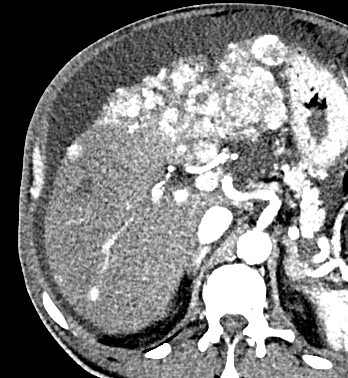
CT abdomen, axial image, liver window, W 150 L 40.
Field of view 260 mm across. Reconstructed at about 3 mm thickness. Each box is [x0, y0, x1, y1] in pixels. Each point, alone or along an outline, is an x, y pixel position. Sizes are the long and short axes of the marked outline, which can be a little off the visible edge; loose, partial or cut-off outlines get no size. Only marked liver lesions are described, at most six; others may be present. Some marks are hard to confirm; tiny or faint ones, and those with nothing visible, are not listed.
Description: Five marked liver lesions are seen on this slice. (1) Large hyperattenuating lesion mostly in the left hepatic lobe, at (230, 100). (2) 13 by 12 mm rounded hypoattenuating lesion in the right liver lobe, within [78, 179, 93, 193]. (3) Hyperattenuating lesion, 13 by 10 mm, in the right lobe, within [68, 146, 81, 161]. (4) Hyperattenuating focal lesion, 12 by 9 mm, in the liver, within [176, 189, 187, 203]. (5) Round hyperattenuating lesion, 10 by 9 mm, in the right liver lobe, toward the back, within [88, 289, 99, 300]. Lesion 1 is hyperattenuating to the liver parenchyma by about 50 HU (80 versus 30 HU). Its attenuation is heterogeneous.
Impression: Multiple liver lesions in both lobes.